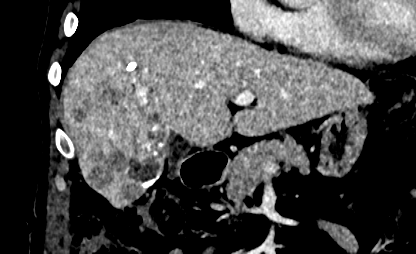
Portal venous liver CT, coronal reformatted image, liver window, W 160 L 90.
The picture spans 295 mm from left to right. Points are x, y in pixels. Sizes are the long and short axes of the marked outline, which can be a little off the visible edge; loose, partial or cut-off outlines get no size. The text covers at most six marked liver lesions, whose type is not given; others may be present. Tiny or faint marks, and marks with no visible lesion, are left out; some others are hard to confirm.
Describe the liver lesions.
At least two marked liver lesions are seen on this plane. (1) Hypoattenuating lesion mainly in the right lobe, subcapsular, 7.0 x 4.3 cm overall, at (139, 165). (2) Hypoattenuating lesion in the right hepatic lobe, at (80, 114). This plane passes near its edge.
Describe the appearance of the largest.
Lesion 1 measures about 75 HU against about 105 HU in the liver around it. It shows heterogeneous contrast enhancement, from about 40 to 110 HU. It could be a cluster of lesions or two adjacent lesions that have merged.